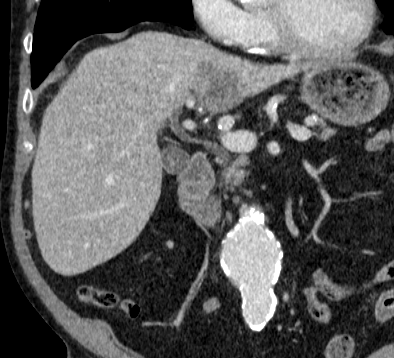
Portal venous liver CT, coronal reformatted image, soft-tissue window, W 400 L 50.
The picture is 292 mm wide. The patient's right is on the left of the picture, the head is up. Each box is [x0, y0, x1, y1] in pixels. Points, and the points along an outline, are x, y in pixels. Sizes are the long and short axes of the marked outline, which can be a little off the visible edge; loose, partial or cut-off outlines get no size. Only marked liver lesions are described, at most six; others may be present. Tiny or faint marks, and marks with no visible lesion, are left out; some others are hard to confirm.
Findings: Hypoattenuating lesion mainly in the left lobe, abutting the liver capsule, about 41 by 37 mm. It measures about 55 HU against about 105 HU in the liver around it. It enhances only in part, measuring from about 20 to 90 HU. Its edge follows 208,59 211,59 212,61 219,63 220,65 231,67 232,69 237,71 242,88 241,95 236,103 222,109 209,109 203,107 198,101 190,96 189,90 197,87 197,67 200,62 207,61.
Summary: Hypoattenuating lesion mainly in the left lobe, up to 4.1 cm here.